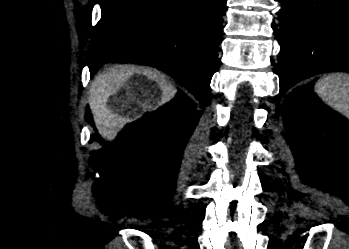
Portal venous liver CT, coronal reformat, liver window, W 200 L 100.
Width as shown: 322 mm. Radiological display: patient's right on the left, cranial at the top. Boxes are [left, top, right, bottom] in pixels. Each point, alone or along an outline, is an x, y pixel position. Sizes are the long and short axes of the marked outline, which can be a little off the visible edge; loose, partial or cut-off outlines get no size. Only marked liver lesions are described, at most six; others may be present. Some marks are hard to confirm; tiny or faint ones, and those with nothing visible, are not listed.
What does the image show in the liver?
There is an oval poorly enhancing, hypoattenuating lesion in the right lobe, abutting the liver capsule, measuring about 52 by 36 mm.
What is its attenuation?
Its attenuation is about 45 HU; the adjacent liver is about 100 HU.
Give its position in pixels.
Its bounding box is [107, 73, 161, 118].